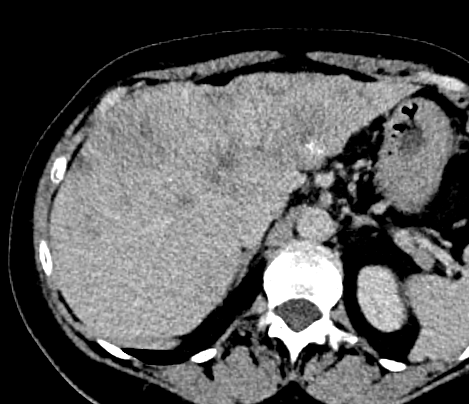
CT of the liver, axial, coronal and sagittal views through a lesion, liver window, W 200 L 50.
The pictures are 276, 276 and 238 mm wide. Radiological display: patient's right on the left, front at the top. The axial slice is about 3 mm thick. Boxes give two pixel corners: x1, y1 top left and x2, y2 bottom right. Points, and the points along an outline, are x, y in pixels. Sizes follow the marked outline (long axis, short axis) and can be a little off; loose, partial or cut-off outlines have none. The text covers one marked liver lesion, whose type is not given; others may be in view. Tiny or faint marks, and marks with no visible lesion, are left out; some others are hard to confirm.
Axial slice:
This slice shows a hypoattenuating lesion in the liver. It measures about 55 HU against about 75 HU in the liver around it. Location on the image: (222, 167).
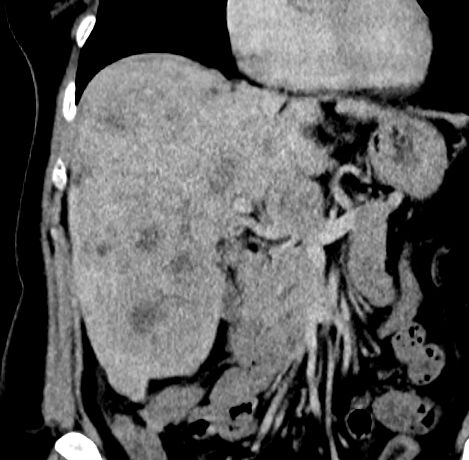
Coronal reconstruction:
28 x 21 mm. Position: x1=204 y1=151 x2=240 y2=196.
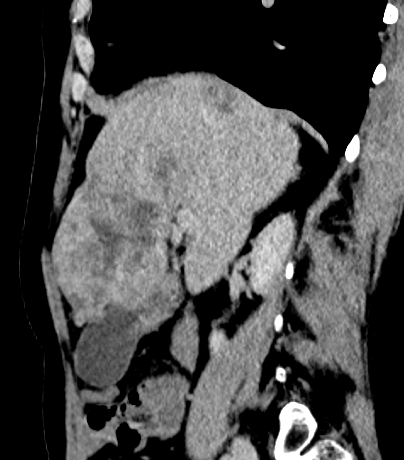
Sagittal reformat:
Position: (167, 176).
Impression: Hypoattenuating lesion in the liver.